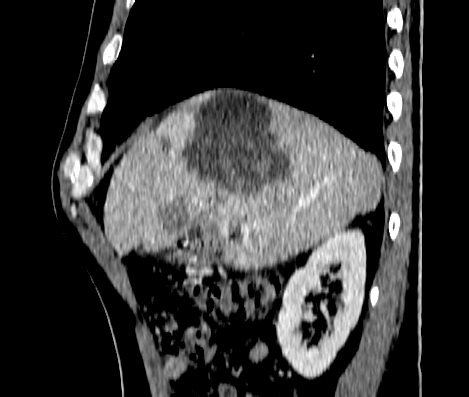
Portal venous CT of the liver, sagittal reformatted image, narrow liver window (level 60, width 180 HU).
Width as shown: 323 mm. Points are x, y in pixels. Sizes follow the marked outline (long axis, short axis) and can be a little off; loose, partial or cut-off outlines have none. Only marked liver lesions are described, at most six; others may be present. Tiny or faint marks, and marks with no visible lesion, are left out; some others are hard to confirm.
{"findings": "There are three marked areas on this plane; they are parts of two liver lesions. (1a) Hypoattenuating part, 78 x 69 mm, in the right hepatic lobe, at (231, 145). (1b) Hypoattenuating part, in the liver, at (174, 218). (2) Ovoid poorly enhancing, hypoattenuating lesion, 11 x 8 mm, in the liver, at (164, 144).", "appearance": "Part 1a's attenuation is about 25 HU; the adjacent liver is about 85 HU.", "impression": "Multiple liver lesions. All are hypoattenuating to the liver."}